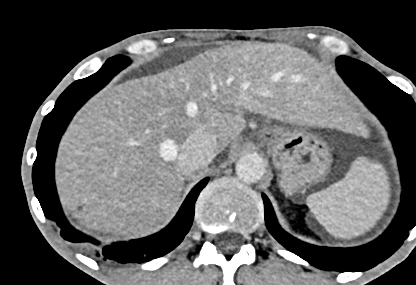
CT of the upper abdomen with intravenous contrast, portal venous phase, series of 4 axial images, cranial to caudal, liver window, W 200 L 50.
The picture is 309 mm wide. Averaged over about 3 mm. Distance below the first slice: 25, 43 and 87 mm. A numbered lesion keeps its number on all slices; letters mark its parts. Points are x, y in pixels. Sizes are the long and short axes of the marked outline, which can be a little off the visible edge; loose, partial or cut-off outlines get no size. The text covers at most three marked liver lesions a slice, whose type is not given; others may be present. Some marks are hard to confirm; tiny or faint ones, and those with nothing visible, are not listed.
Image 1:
(1) This slice shows a hypoattenuating lesion in the right hepatic lobe, toward the back, about 0.5 cm. It is too small to characterize. Position: (79, 207).
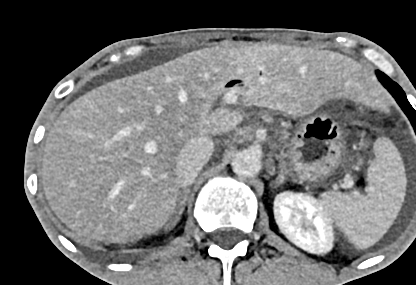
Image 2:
No marked lesion here.
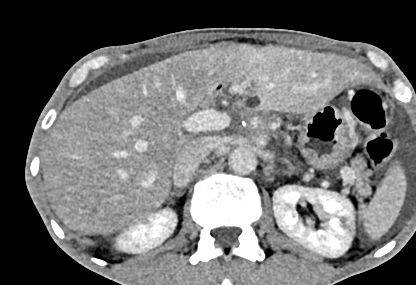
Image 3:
(2) There is a hypoattenuating focal lesion in the left liver lobe, measuring about 0.9 cm. Position: (252, 102).
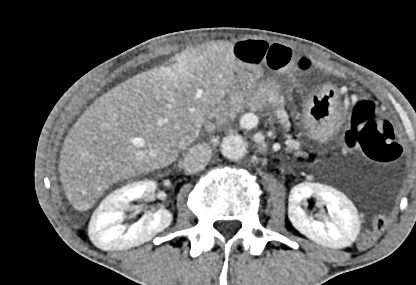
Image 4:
No liver lesion is outlined on this slice.
Impression: Two liver lesions are marked in the scan in both lobes.